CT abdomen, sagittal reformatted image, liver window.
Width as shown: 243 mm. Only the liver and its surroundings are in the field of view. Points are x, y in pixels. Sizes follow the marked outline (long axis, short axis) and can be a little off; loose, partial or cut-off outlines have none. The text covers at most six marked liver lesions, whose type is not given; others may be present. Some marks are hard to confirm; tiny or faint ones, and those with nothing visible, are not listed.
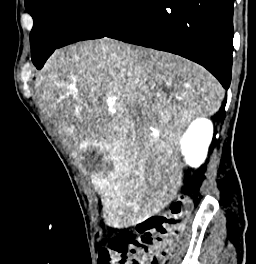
Findings: Oval hypoattenuating mass in the right liver lobe, about 36 x 27 mm. Its attenuation is about 55 HU; the adjacent liver is about 95 HU.
Summary: Oval hypoattenuating mass, 3.6 cm, in the right liver lobe.